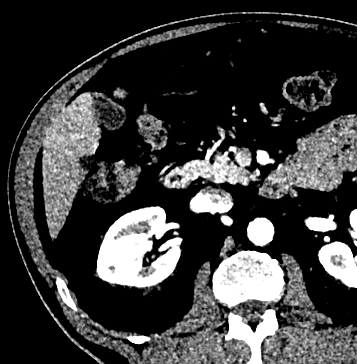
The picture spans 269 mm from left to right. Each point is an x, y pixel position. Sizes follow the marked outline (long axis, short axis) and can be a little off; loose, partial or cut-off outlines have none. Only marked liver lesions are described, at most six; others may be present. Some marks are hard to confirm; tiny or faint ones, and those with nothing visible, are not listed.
CT of the liver, axial slice, narrow liver window (level 60, width 160 HU).
Findings: This slice shows a rounded hypoattenuating lesion in the right hepatic lobe, subcapsular, about 10 x 9 mm. It is hypoattenuating to the liver parenchyma by about 85 HU (-10 versus 75 HU). It is well defined. It lies at (84, 162).
Impression: Rounded hypoattenuating lesion in the right hepatic lobe, 1.0 cm on this slice.